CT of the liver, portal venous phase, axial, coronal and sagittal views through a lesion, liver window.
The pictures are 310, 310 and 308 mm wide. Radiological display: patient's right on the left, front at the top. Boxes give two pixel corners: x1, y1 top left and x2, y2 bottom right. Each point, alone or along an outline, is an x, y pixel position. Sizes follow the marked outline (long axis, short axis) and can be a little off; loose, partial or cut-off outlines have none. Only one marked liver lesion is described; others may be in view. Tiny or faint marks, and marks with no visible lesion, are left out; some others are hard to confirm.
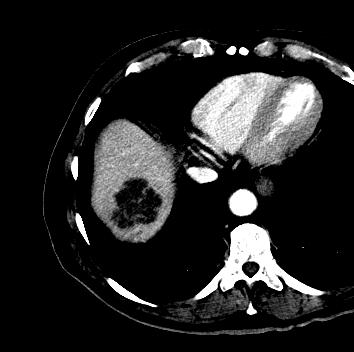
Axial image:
Hypoattenuating mass lesion in the right lobe, about 4.8 x 4.2 cm. It is hypoattenuating to the liver parenchyma by about 80 HU (30 versus 110 HU). Its margin is well defined. Position: x1=111 y1=178 x2=161 y2=228.
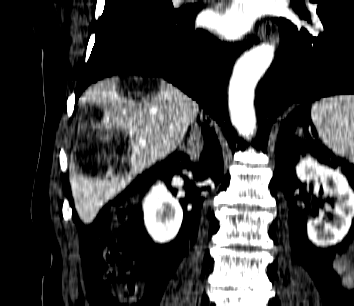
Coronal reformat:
4.0 x 2.8 cm. It lies within x1=116 y1=71 x2=160 y2=102.
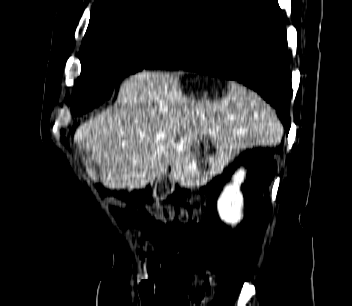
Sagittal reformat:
4.4 x 2.9 cm. Its bounding box is x1=180 y1=71 x2=228 y2=102.
IMPRESSION: The lesion has a longest axial diameter of 49 mm over all slices, spans 28 mm from top to bottom and holds about 28 mL.